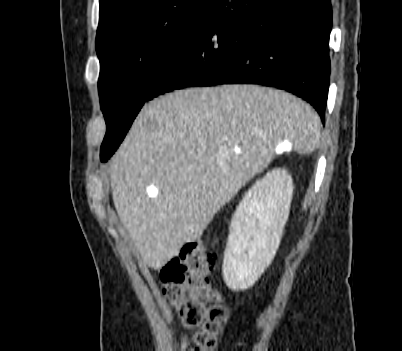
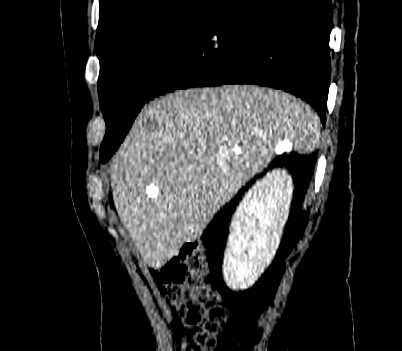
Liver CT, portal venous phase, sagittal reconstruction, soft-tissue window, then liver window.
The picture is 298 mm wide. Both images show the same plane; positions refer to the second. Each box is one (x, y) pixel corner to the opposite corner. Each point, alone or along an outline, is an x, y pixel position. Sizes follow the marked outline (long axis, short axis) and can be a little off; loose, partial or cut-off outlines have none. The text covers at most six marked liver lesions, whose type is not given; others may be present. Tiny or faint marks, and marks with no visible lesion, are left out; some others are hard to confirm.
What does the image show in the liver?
Three marked liver lesions are seen on this plane. (1) 1.1 x 0.8 cm markedly hyperattenuating lesion in the right liver lobe, posteriorly, subcapsular, outline 282,140 287,140 290,147 288,148 288,150 285,150 284,153 279,153 277,148. (2) 1.0 x 0.9 cm round markedly hyperattenuating lesion in the right lobe, anteriorly, outline 151,184 153,186 156,186 156,196 148,196 148,194 146,193 147,186 150,186. (3) Hypoattenuating lesion in the right hepatic lobe, toward the front, at (150, 125).
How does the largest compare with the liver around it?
A markedly hyperattenuating focus of over 500 HU lies within lesion 1 at (285, 145).